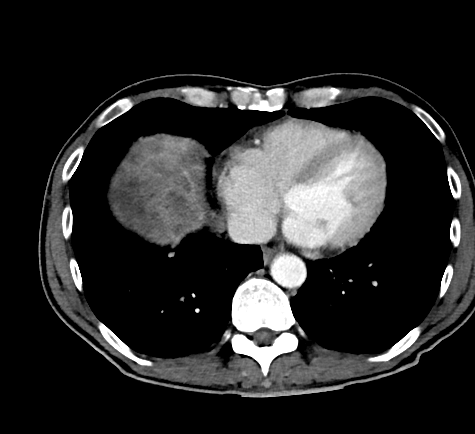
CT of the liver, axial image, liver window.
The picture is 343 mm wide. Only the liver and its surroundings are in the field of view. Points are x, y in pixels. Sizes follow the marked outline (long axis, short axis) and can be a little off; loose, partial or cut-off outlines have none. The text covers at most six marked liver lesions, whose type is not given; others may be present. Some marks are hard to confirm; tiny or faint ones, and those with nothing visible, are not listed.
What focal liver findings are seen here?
Large hypoattenuating mass mostly in the right hepatic lobe.
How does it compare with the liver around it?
It measures about 50 HU against about 105 HU in the liver around it.
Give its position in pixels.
It lies at (154, 189).